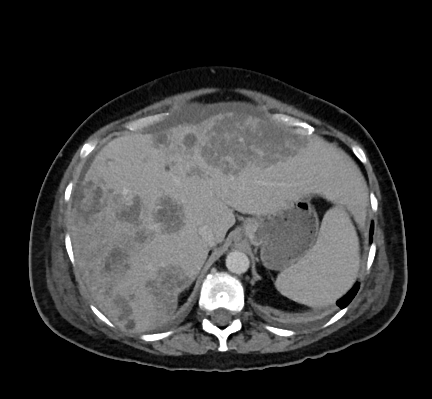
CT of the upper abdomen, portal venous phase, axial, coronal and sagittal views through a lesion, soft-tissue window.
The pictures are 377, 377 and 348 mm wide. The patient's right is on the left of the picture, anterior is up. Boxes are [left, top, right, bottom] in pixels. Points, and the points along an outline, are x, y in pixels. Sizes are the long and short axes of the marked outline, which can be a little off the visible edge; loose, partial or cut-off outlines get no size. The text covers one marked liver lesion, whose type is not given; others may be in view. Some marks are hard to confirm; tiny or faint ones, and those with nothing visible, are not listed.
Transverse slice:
A poorly enhancing, hypoattenuating mass is seen mainly in the right lobe, subcapsular; it measures about 4.4 x 3.1 cm on this slice. Its attenuation is about 45 HU; the adjacent liver is about 80 HU. Its bounding box is [145, 265, 190, 313].
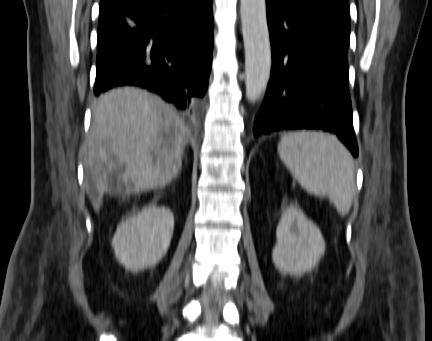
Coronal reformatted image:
Position: (166, 152).
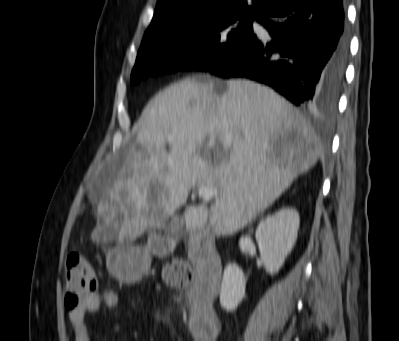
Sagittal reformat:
5.0 x 4.3 cm. Location on the image: [266, 115, 314, 171].
Impression: Poorly enhancing, hypoattenuating mass mainly in the right lobe.